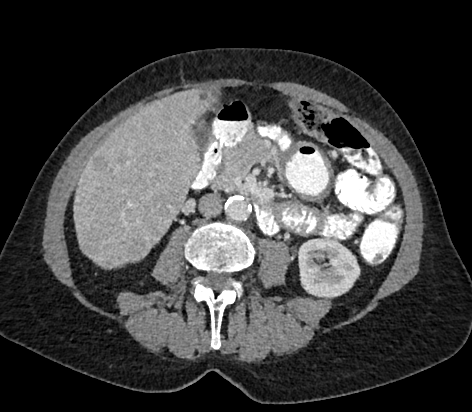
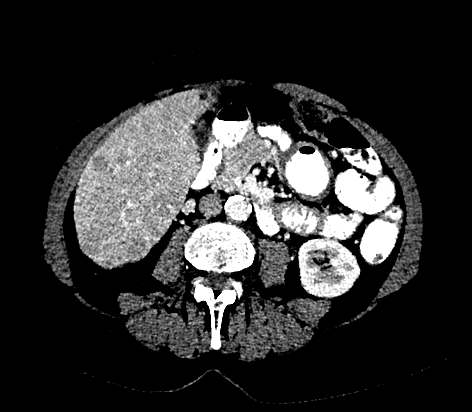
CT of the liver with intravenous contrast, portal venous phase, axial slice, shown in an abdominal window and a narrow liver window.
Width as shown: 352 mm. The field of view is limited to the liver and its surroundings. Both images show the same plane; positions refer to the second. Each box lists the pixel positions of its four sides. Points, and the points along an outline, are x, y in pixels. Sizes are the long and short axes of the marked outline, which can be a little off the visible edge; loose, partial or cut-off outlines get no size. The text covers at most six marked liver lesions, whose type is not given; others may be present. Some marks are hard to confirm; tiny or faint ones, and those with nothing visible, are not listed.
Description: At least three marked liver lesions are seen on this slice. (1) Round hypoattenuating focal lesion in the right hepatic lobe, at (134, 247). This slice passes near its lower end. (2) Slightly hypoattenuating lesion in the right lobe, at (100, 163). This slice passes near its lower end. (3) Hypoattenuating lesion, 0.4 cm, in the left liver lobe, within left=200, top=94, right=204, bottom=98. At this size, lesion 3 is too small to characterize. Lesion 1 is hypoattenuating to the liver parenchyma by about 20 HU (85 versus 105 HU).
Summary: Multiple liver lesions in both lobes. All are hypoattenuating to the liver.